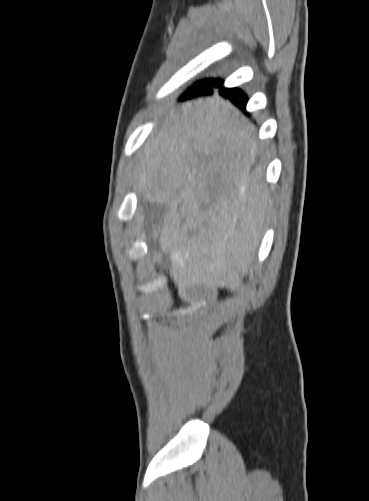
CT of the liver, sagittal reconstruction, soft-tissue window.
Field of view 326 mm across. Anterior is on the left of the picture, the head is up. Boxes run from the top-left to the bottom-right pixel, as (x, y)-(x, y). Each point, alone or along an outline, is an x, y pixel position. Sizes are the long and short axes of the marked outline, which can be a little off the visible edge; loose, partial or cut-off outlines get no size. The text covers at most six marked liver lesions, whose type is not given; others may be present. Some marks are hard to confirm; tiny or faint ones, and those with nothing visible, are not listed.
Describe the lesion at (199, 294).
Oval hypoattenuating focal lesion in the right lobe, about 25 x 19 mm. It is hypoattenuating to the liver parenchyma by about 35 HU (45 versus 80 HU).
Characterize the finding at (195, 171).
Large lobulated heterogeneous lesion in the right hepatic lobe, subcapsular. It could be a cluster of lesions or two adjacent lesions that have merged.